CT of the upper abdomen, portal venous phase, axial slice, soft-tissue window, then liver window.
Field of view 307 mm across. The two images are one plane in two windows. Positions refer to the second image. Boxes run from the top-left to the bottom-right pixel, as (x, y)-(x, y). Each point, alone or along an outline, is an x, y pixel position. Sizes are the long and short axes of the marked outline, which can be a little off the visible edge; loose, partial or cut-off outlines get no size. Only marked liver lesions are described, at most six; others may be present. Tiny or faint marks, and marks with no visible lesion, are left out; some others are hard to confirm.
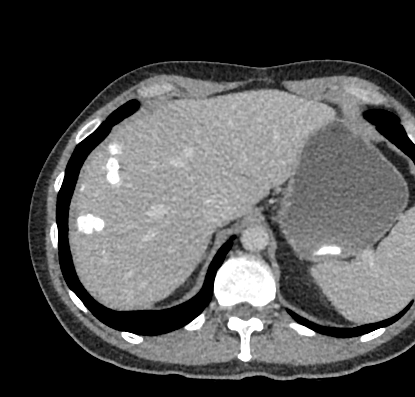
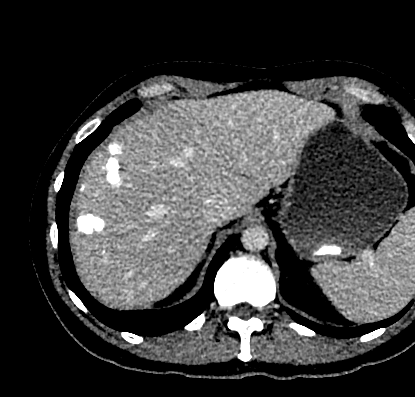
Three marked liver lesions are seen on this slice. (1) Ovoid markedly hyperattenuating focal lesion, 21 x 15 mm, in the right liver lobe, within (76, 214)-(103, 233). (2) Markedly hyperattenuating lesion, 18 x 10 mm, in the right liver lobe, within (106, 159)-(119, 182). (3) Hyperattenuating lesion in the right liver lobe, anteriorly, at (113, 148). A markedly hyperattenuating focus of over 300 HU lies within lesion 1 at (98, 224).